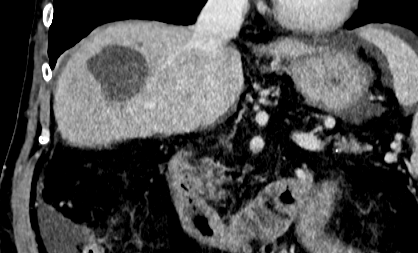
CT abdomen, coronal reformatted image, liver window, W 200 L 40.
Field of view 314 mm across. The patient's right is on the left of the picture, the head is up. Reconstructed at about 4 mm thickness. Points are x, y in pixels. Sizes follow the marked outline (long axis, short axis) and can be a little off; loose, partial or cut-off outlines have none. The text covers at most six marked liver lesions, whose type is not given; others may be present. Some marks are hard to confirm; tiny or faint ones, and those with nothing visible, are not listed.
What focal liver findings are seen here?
There is a round hypoattenuating focal lesion in the right liver lobe, measuring about 47 by 44 mm.
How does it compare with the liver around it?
It is hypoattenuating to the liver parenchyma by about 55 HU (10 versus 65 HU). It is well defined.